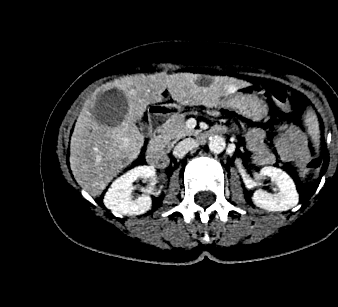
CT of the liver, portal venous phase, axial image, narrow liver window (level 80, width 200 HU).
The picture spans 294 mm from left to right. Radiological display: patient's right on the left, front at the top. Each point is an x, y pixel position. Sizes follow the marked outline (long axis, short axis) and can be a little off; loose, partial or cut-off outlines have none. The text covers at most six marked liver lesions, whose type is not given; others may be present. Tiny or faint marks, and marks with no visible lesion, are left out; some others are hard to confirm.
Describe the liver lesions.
At least three marked liver lesions are seen on this slice. (1) 35 by 33 mm rounded hypoattenuating, poorly enhancing lesion in the right lobe, toward the front, at (110, 107). (2) Oval hypoattenuating, poorly enhancing lesion, 15 by 11 mm, in the left lobe, subcapsular, at (204, 81). (3) Hyperattenuating focal lesion, 9 by 5 mm, in the left hepatic lobe, at (232, 89). Lesion 3 is too small to characterize.
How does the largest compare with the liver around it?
Lesion 1's attenuation is about 45 HU; the adjacent liver is about 100 HU.